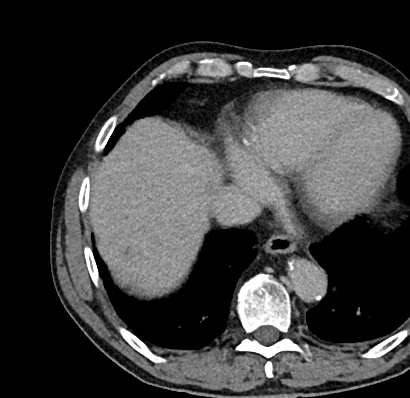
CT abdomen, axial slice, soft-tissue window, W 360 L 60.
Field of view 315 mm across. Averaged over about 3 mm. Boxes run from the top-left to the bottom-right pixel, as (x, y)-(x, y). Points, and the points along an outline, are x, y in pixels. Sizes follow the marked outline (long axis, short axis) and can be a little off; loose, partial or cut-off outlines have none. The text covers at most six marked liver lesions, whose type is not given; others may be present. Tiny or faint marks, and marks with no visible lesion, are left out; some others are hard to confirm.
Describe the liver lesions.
A hypoattenuating lesion is seen in the right lobe.
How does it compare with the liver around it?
Its attenuation is about 50 HU; the adjacent liver is about 85 HU.
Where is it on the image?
Position: (127, 252).